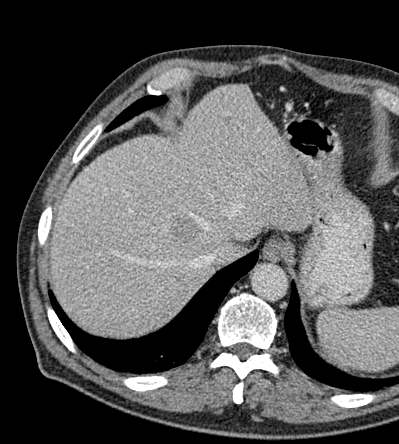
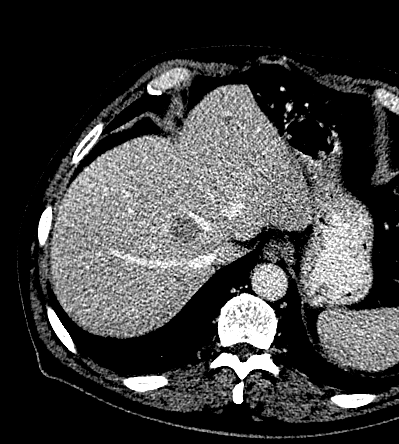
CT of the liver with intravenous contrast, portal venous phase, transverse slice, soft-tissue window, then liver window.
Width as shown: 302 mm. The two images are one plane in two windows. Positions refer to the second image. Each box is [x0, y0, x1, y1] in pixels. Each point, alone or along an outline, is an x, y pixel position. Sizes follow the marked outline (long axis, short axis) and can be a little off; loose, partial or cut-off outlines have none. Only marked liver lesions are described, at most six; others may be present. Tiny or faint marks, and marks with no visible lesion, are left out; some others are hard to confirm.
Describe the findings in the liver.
A hypoattenuating lesion is seen in the liver; it measures about 23 x 20 mm on this slice.
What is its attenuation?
It is hypoattenuating to the liver parenchyma by about 30 HU (70 versus 100 HU).
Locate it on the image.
Its edge follows 175,217 188,217 197,224 199,232 193,240 188,243 178,243 173,240 170,229.